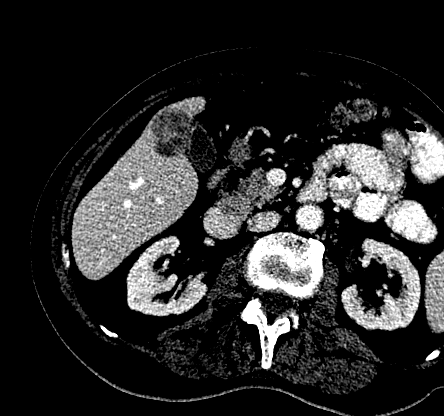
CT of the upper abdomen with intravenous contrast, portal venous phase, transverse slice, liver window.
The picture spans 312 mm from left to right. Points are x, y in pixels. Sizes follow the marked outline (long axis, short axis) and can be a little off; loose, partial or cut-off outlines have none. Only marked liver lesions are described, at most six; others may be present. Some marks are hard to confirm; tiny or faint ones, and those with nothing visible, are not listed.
Rounded hypoattenuating lesion in the liver, subcapsular, about 3.5 x 3.1 cm. Its attenuation is about 60 HU; the adjacent liver is about 115 HU.